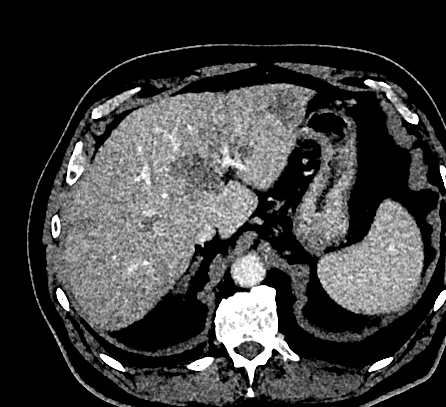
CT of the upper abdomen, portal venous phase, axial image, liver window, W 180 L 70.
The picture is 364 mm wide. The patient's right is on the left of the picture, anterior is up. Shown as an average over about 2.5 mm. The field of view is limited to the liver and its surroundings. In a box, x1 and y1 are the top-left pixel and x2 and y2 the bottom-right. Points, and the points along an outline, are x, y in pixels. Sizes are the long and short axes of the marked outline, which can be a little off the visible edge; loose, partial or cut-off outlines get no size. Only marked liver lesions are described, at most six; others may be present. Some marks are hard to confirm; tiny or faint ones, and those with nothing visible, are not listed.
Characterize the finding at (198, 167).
Large hypoattenuating lesion mainly in the left lobe. Its attenuation is about 65 HU; the adjacent liver is about 90 HU. Its outline is notched, as when neighboring lesions touch.
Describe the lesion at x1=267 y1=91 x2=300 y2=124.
Rounded hypoattenuating lesion in the left liver lobe, about 28 x 27 mm. It measures about 55 HU against about 80 HU in the liver around it.